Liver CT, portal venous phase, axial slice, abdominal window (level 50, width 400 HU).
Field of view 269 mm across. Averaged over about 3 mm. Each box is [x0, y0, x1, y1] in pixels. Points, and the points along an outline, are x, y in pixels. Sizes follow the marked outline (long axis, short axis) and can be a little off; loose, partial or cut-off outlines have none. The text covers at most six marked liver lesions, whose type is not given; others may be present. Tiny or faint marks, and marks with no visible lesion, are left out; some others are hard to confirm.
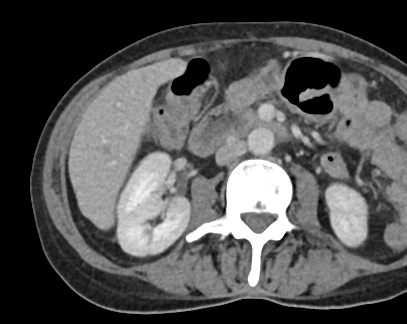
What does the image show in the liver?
Hypoattenuating lesion in the right liver lobe, about 6 mm. It is too small to characterize.
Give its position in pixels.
It lies within [103, 146, 110, 154].